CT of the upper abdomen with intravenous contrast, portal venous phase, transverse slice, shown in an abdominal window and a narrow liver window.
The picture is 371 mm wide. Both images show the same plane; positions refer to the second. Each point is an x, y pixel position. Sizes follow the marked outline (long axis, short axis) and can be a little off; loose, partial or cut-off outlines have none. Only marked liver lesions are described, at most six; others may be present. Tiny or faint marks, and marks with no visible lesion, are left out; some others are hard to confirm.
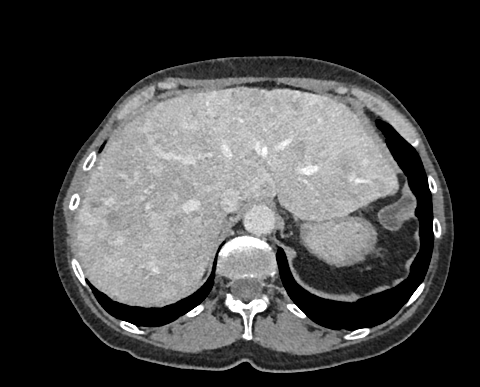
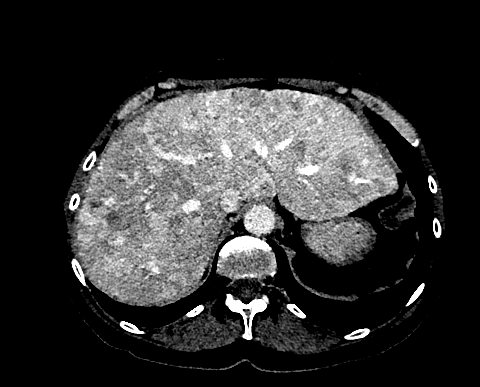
- Findings: This slice shows at least five marked liver lesions. (1) Hypoattenuating lesion, in the left liver lobe, subcapsular, at (280, 100). (2) Lesion, in the left liver lobe, at (344, 165). (3) Round hypoattenuating lesion, 1.1 x 1.0 cm, in the right lobe, at (113, 218). (4) Hypoattenuating lesion in the left liver lobe, at (299, 147). This slice passes near its lower end. (5) 1.0 x 0.7 cm oval hypoattenuating lesion in the right hepatic lobe, at (94, 203).
- Appearance: Lesion 1 is hypoattenuating to the liver parenchyma by about 20 HU (115 versus 135 HU). It could be a cluster of lesions or two adjacent lesions that have merged.
- Impression: Multiple liver lesions in both lobes.